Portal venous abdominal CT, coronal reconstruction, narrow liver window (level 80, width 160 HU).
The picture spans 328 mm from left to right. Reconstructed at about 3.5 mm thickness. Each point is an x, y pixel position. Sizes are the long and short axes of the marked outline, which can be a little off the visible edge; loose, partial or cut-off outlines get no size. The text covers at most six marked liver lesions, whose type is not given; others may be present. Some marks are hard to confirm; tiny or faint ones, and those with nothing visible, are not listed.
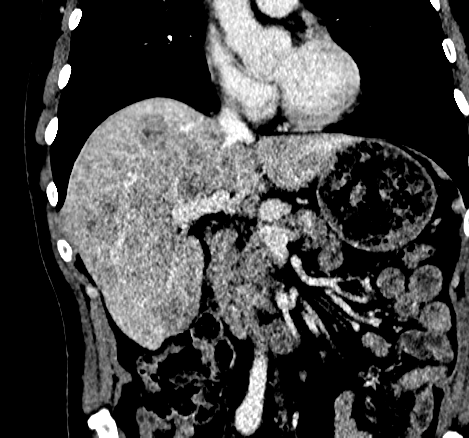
FINDINGS: There are at least eight marked areas on this plane; they are parts of at least four liver lesions. (1a) Slightly hypoattenuating part, in the liver, at (152, 204). (2) Oval hypoattenuating lesion, 30 by 21 mm, in the liver, at (173, 310). (3) Rounded hypoattenuating lesion, 25 by 21 mm, in the liver, at (155, 131). (1b) Ovoid hypoattenuating part, 19 by 14 mm, in the liver, at (189, 187). (4a) Slightly hypoattenuating part, in the liver, at (160, 246). (1c) Hypoattenuating part, 15 by 12 mm, in the right hepatic lobe, at (109, 204). Part 1a measures about 85 HU against about 100 HU in the liver around it.
IMPRESSION: Multiple liver lesions. All are hypoattenuating to the liver.